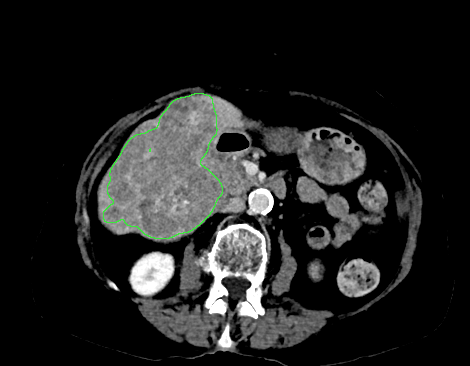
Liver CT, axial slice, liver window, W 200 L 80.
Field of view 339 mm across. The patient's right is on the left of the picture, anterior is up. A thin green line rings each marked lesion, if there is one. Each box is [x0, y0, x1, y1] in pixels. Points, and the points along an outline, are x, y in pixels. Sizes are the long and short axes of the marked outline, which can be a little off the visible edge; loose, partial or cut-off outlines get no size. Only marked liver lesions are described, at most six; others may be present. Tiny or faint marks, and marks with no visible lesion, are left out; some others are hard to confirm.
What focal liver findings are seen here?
A mass is seen in the liver, subcapsular; it measures about 11.6 x 7.8 cm on this slice.